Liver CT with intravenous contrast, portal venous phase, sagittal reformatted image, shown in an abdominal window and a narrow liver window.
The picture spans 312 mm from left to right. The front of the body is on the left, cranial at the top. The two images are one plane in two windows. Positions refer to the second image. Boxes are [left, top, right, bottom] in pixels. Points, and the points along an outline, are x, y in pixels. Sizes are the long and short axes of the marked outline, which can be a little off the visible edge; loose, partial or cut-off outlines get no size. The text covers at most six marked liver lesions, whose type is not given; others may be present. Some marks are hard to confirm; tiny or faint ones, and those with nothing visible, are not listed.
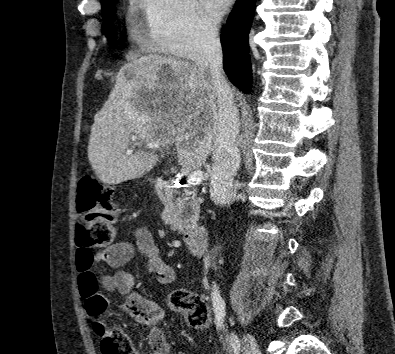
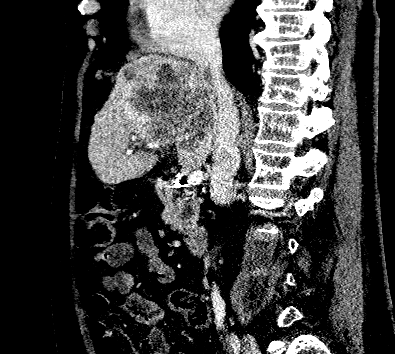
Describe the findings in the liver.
There is a large hypoattenuating lesion mostly in the left hepatic lobe.
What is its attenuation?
It measures about 60 HU against about 105 HU in the liver around it. It is partially enhancing, ranging from about 20 to 105 HU. Its outline is notched, as when neighboring lesions touch.
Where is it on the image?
It lies at (177, 112).